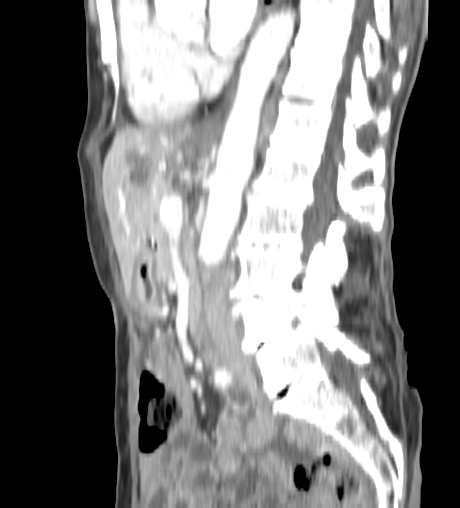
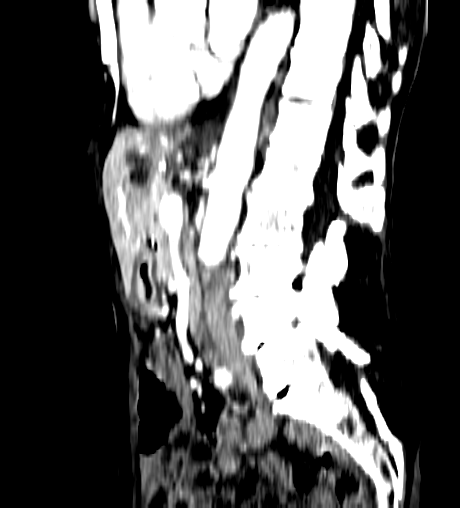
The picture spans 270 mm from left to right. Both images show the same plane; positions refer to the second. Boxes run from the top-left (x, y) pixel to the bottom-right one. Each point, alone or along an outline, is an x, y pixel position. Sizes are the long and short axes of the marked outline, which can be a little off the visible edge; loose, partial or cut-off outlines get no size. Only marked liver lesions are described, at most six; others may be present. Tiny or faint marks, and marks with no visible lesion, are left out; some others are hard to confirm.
CT of the upper abdomen, sagittal reconstruction, soft-tissue window, then liver window.
{"findings": "A hypoattenuating focal lesion is seen in the left hepatic lobe; it measures about 2.5 x 1.7 cm on this plane.", "appearance": "Its attenuation is about 70 HU; the adjacent liver is about 145 HU.", "position": "(122, 149) to (153, 187).", "impression": "Hypoattenuating focal lesion in the left hepatic lobe, up to 2.5 cm here."}